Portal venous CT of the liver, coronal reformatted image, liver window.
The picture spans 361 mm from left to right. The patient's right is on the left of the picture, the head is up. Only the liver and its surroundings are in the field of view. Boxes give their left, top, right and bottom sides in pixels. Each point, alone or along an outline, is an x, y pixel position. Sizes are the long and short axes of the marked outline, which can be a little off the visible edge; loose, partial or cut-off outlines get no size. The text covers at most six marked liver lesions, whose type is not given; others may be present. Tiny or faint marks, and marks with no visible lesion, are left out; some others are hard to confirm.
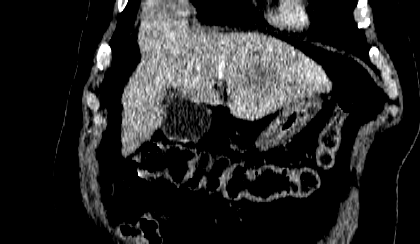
On this image: This plane shows at least two marked liver lesions. (1) 50 x 39 mm faintly hypoattenuating mass lesion in the left hepatic lobe, within left=235, top=49, right=283, bottom=106. (2) Faintly hypoattenuating lesion, in the liver, at (169, 10). Lesion 1 measures about 75 HU against about 90 HU in the liver around it.
IMPRESSION: Multiple liver lesions, up to 5.0 cm here.